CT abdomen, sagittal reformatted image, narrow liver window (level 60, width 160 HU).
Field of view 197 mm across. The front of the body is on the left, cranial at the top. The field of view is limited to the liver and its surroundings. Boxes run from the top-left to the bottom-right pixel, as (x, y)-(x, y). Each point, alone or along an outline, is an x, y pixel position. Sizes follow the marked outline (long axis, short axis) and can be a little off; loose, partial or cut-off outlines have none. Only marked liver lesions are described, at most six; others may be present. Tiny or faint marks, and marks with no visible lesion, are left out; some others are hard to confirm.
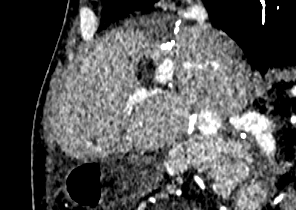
A hypoattenuating lesion is seen in the liver. Location on the image: (146, 66).